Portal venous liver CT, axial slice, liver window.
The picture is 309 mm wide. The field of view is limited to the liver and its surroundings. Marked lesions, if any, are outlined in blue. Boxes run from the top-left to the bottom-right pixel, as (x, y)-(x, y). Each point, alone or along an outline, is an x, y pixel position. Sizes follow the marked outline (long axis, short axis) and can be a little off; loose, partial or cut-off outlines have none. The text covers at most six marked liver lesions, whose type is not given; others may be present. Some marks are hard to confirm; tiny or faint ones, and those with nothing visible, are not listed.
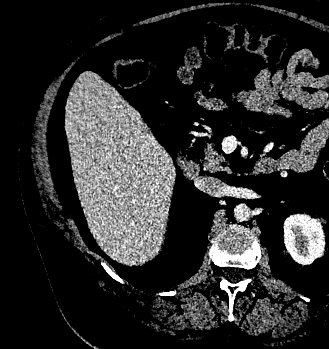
On this image: No marked lesion here. The liver measures about 100 HU.